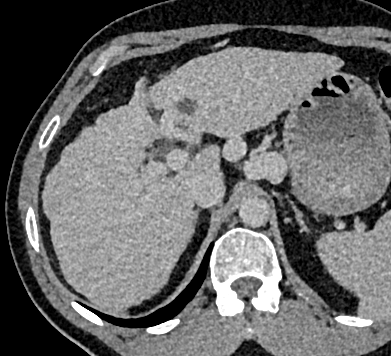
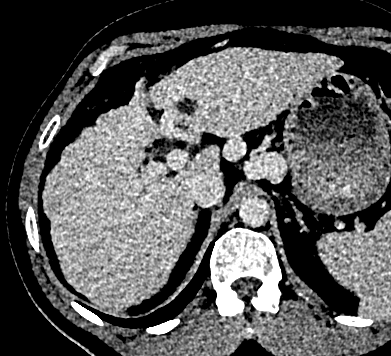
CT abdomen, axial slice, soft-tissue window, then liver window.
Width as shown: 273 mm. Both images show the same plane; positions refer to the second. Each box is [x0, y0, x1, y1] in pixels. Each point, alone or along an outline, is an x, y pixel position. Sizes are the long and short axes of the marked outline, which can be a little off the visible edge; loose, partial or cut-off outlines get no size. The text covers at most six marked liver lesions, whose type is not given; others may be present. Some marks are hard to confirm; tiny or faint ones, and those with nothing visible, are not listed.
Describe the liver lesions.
Hypoattenuating lesion in the liver, about 15 x 12 mm.
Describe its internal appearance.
It is hypoattenuating to the liver parenchyma by about 90 HU (10 versus 100 HU). It is well circumscribed.
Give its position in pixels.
Its bounding box is [176, 98, 197, 114].